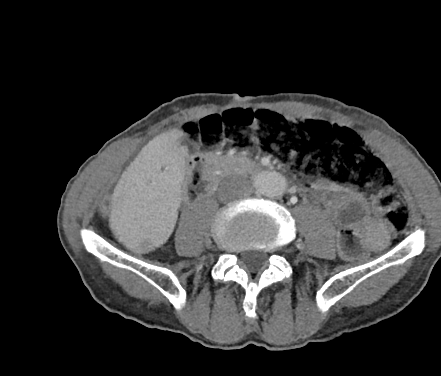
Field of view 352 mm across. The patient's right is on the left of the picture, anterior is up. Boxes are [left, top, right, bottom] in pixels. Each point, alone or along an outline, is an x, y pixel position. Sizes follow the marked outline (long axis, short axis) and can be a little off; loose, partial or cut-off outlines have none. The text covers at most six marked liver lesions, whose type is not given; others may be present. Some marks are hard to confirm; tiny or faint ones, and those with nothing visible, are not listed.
Portal venous abdominal CT, axial slice, soft-tissue window.
There is a hypoattenuating lesion in the right hepatic lobe, toward the back. This slice passes near its upper end. It lies at (145, 244).